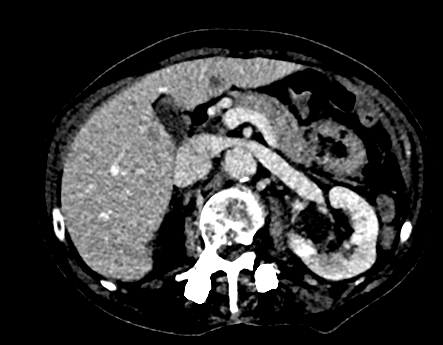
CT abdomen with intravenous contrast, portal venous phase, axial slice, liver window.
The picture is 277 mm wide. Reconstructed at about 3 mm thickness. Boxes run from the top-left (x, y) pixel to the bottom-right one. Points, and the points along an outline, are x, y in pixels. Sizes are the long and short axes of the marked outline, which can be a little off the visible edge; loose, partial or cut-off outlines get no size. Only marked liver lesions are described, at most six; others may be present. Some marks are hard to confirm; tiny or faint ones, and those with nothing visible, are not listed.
A hypoattenuating lesion is seen in the left hepatic lobe; it measures about 9 mm on this slice. It lies within (209, 77) to (223, 89).